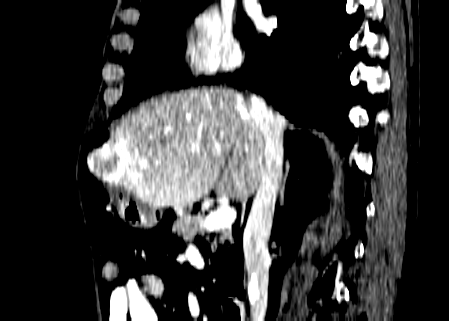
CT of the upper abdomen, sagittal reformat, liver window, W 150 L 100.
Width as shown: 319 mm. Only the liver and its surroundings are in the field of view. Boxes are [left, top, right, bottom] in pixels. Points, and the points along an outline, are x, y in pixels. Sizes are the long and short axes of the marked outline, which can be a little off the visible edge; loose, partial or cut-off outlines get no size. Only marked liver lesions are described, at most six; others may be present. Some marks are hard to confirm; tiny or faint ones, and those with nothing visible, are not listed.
FINDINGS: Lesion in the left hepatic lobe, subcapsular. It lies at (105, 169).
Impression: Lesion in the left hepatic lobe.